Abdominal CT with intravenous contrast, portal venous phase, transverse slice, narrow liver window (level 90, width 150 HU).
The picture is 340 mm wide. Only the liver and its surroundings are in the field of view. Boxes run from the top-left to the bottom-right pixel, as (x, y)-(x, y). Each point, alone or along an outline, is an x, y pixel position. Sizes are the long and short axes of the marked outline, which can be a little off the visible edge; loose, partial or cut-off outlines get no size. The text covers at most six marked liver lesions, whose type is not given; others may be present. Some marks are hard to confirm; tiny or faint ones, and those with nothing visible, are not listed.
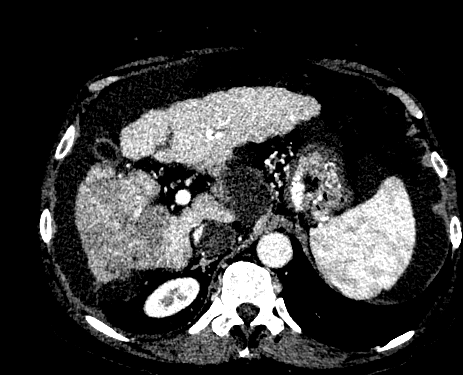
On this image: This slice shows at least two marked liver lesions. (1) Mildly hypoattenuating mass, in the right lobe, at (147, 230). This slice passes near its lower end. (2) Slightly hypoattenuating lesion in the right hepatic lobe, at (106, 189). This slice passes near its lower end. Lesion 1 is hypoattenuating to the liver parenchyma by about 15 HU (90 versus 105 HU).
IMPRESSION: Multiple liver lesions in the right lobe.